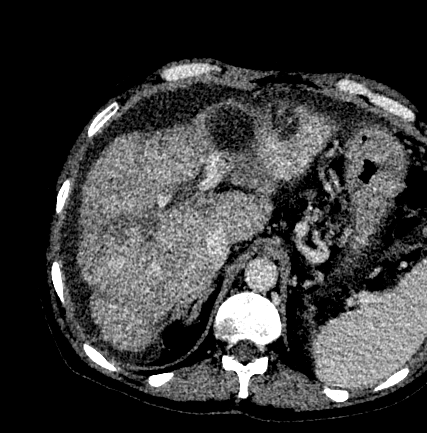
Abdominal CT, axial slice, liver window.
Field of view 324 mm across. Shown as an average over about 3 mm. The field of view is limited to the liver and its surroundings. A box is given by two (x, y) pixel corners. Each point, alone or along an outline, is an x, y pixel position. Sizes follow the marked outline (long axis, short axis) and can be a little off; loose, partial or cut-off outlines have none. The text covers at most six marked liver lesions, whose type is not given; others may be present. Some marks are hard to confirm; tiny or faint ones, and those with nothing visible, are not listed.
Findings: Two marked liver lesions are seen on this slice. (1) 42 by 36 mm hypoattenuating focal lesion in the left lobe, within (205, 105)-(254, 153). (2) Hypoattenuating focal lesion, 26 by 22 mm, in the left liver lobe, within (271, 106)-(298, 139). Lesion 1's attenuation is about 20 HU; the adjacent liver is about 70 HU.
Summary: Multiple liver lesions in the left lobe, up to 4.2 cm here.